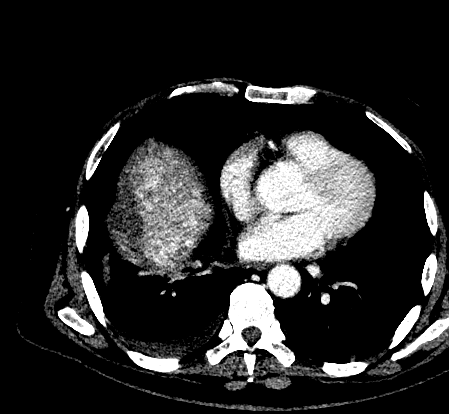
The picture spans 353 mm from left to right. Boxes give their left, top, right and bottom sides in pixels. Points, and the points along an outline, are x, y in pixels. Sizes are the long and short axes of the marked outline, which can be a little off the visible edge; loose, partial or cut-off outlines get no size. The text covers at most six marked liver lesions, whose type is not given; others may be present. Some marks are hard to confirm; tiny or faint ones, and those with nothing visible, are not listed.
Abdominal CT, portal venous phase, axial slice, liver window.
This slice shows a hypoattenuating lesion in the right liver lobe. This slice passes near its upper end. It measures about 65 HU against about 100 HU in the liver around it. Position: (181, 257).